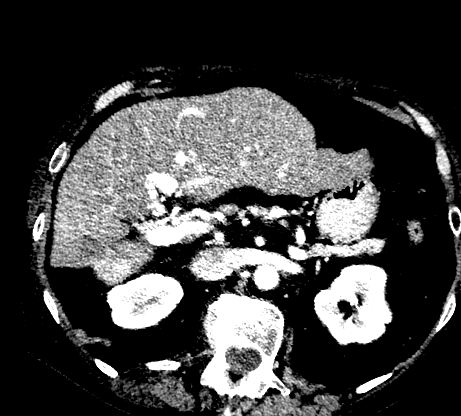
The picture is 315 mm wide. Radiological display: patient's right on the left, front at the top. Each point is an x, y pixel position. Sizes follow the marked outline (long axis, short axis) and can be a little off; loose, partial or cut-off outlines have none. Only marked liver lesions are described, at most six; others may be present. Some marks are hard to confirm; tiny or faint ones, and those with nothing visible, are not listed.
CT abdomen, axial image, liver window.
- Findings: This slice shows a hyperattenuating lesion in the right liver lobe, toward the back.
- Appearance: It is hyperattenuating to the liver parenchyma by about 35 HU (90 versus 55 HU).
- Position: (113, 273).
- Impression: Hyperattenuating lesion in the right liver lobe on this slice.